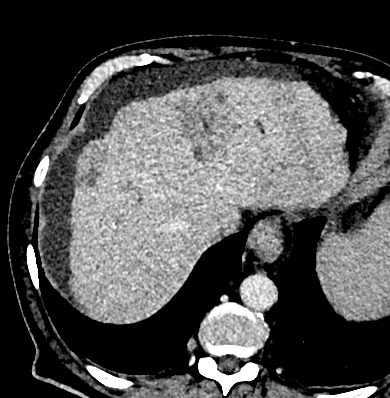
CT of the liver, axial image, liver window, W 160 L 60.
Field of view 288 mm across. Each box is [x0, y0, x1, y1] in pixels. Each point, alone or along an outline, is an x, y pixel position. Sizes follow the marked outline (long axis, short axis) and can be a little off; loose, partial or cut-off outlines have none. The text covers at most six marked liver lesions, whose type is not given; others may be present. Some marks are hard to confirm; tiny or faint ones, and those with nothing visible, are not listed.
There are three marked areas on this slice; they are parts of two liver lesions. (1a) Slightly hypoattenuating part in the left liver lobe, at (205, 127). (2) Hypoattenuating lesion in the right liver lobe, at (92, 172). (1b) Hypoattenuating part, 0.7 cm, in the left lobe, within [216, 95, 223, 103]. Part 1a measures about 70 HU against about 85 HU in the liver around it.